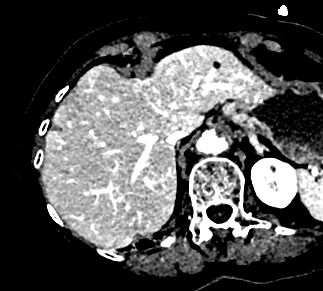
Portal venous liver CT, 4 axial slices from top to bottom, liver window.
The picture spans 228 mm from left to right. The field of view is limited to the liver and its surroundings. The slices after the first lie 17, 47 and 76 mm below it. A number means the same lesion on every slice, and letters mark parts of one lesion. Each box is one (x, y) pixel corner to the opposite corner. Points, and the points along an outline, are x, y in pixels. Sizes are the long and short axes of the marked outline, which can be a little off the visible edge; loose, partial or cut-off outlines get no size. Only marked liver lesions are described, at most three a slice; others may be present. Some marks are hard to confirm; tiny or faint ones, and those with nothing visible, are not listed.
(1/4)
(1) A hypoattenuating focal lesion is seen in the left liver lobe; it measures about 5 mm on this slice. It is too small to characterize. Its bounding box is (214, 62) to (219, 68).
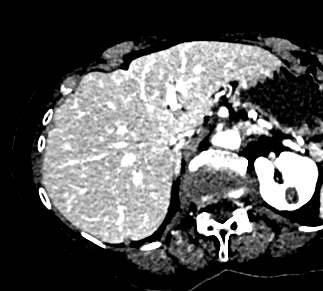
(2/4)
No marked lesion here.
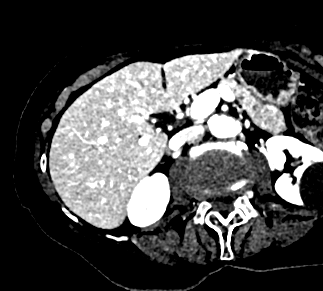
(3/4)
No liver lesion is outlined on this slice.
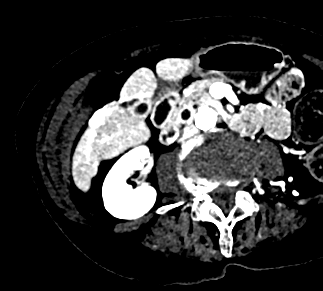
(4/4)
(2) There is an oval markedly hyperattenuating lesion in the right hepatic lobe, subcapsular, measuring about 17 by 10 mm. A markedly hyperattenuating focus of over 300 HU lies within it at (98, 118). Its bounding box is (89, 107) to (107, 125).
IMPRESSION: The scan holds two marked liver lesions in both lobes. The largest has a longest axial diameter of 17 mm over all slices, spans 8 mm from top to bottom and holds about 0.59 mL.